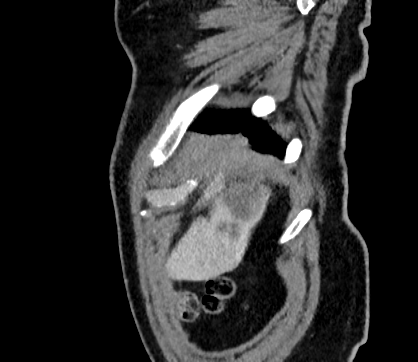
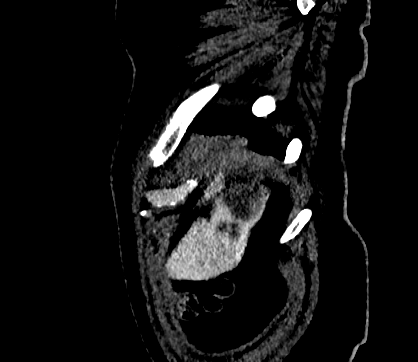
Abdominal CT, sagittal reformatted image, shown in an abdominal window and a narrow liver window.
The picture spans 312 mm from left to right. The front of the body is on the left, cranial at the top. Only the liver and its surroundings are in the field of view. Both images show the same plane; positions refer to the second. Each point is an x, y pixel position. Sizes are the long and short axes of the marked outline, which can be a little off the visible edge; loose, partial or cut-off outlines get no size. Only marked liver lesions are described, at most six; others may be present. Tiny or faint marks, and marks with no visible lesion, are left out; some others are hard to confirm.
- Findings: There is a large hypoattenuating lesion in the right hepatic lobe.
- Appearance: It measures about 45 HU against about 100 HU in the liver around it. It could be a cluster of lesions or two adjacent lesions that have merged.
- Position: (244, 201).
- Impression: Large hypoattenuating lesion in the right hepatic lobe.